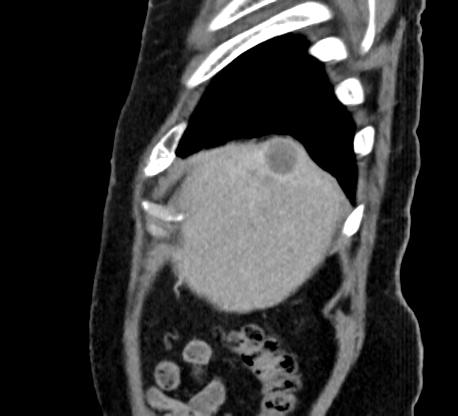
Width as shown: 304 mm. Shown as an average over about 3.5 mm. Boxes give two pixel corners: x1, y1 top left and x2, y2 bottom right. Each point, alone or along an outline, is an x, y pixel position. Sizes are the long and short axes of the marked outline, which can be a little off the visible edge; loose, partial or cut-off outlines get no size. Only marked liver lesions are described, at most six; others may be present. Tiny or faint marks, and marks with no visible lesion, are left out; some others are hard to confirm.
Abdominal CT with intravenous contrast, portal venous phase, sagittal reformatted image, abdominal window (level 50, width 350 HU).
Description: This plane shows at least two marked liver lesions. (1) Round hypoattenuating, poorly enhancing lesion, 2.3 x 2.2 cm, in the right hepatic lobe, outline 275,142 289,143 296,151 296,162 291,171 286,172 285,174 278,174 277,172 271,171 267,163 267,151 269,146. (2) 0.5 cm hypoattenuating focal lesion in the right hepatic lobe, within x1=250 y1=170 x2=256 y2=175. At this size, lesion 2 is too small to characterize. Lesion 1's attenuation is about 50 HU; the adjacent liver is about 105 HU.
Summary: Multiple liver lesions in the right lobe, up to 2.3 cm here.